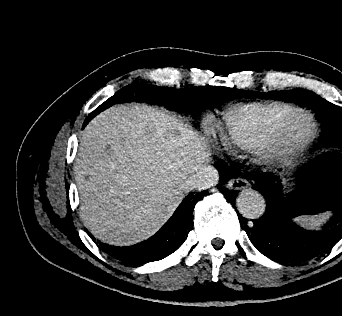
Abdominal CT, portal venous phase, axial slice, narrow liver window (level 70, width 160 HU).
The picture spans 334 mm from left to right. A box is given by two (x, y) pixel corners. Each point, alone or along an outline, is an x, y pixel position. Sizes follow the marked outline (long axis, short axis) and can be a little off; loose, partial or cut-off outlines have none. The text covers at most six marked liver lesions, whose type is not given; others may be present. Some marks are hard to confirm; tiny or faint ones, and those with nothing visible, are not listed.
{"findings": "Three marked liver lesions are seen on this slice. (1) Hypoattenuating lesion, in the liver, at (174, 132). This slice passes near its upper end. (2) 8 mm hypoattenuating lesion in the right hepatic lobe, outline (107, 145) (109, 145) (111, 149) (111, 151) (108, 153) (105, 151) (105, 147). (3) Hypoattenuating focal lesion, 6 mm, in the right lobe, within (84, 175)-(89, 179). Lesions 2 and 3 are too small to characterize.", "appearance": "Lesion 1's attenuation is about 80 HU; the adjacent liver is about 100 HU.", "impression": "Multiple liver lesions. All are hypoattenuating to the liver."}